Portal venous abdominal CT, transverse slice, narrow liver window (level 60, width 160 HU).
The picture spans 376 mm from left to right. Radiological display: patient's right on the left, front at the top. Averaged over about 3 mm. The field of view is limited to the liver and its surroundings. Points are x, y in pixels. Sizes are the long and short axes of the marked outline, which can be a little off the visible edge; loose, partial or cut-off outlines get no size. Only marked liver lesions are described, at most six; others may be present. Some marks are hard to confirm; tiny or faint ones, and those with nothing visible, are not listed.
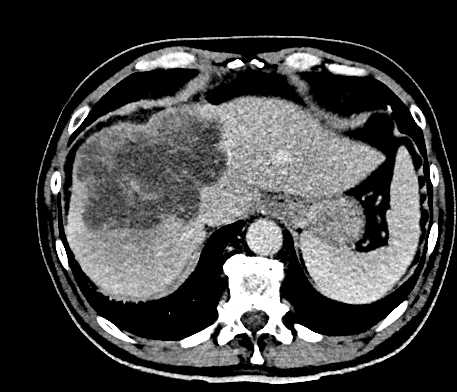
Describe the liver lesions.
There is a poorly enhancing, hypoattenuating mass lesion mainly in the right lobe, measuring about 141 x 99 mm.
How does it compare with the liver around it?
It is hypoattenuating to the liver parenchyma by about 45 HU (35 versus 80 HU).